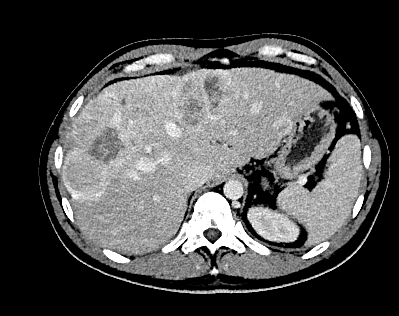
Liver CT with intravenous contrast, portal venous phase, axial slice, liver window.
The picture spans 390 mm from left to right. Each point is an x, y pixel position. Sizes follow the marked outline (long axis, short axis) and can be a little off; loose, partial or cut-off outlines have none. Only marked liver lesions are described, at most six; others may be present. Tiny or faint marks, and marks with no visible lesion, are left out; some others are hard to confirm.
This slice shows at least three marked areas, which belong to at least two liver lesions. (1a) Nearly isoattenuating part, 100 by 53 mm, in the right liver lobe, at (100, 136). (2) 62 by 49 mm lesion with heterogeneous enhancement in the left liver lobe, at (203, 94). (1b) 6 mm hypoattenuating part in the right lobe, at (123, 101). Part 1a measures about 85 HU against about 80 HU in the liver around it.